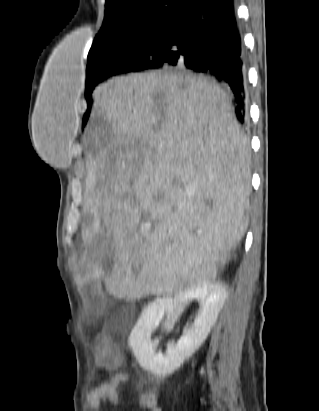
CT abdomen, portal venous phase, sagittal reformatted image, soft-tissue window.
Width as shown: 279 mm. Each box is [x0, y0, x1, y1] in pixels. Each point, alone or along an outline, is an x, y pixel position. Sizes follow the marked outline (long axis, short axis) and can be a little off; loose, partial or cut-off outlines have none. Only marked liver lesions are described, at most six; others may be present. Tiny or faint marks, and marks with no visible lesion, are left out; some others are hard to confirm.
{"findings": "There are at least six marked areas on this plane; they are parts of at least five liver lesions. (1a) Large hypoattenuating part in the liver, at (119, 159). (2) Poorly enhancing, hypoattenuating lesion in the right liver lobe, 37 x 15 mm overall, within [152, 89, 168, 129]. (3) Hypoattenuating focal lesion, in the right liver lobe, at (160, 195). (1b) Poorly enhancing, hypoattenuating part, 14 x 12 mm, in the liver, within [81, 213, 94, 229]. (4) 11 x 9 mm poorly enhancing, hypoattenuating lesion in the right hepatic lobe, within [203, 199, 213, 208]. (5) 10 x 9 mm poorly enhancing, hypoattenuating lesion in the right lobe, within [178, 79, 188, 88].", "appearance": "Part 1a is hypoattenuating to the liver parenchyma by about 25 HU (65 versus 90 HU). It may consist of adjoining lesions.", "impression": "Multiple liver lesions. All are hypoattenuating to the liver."}